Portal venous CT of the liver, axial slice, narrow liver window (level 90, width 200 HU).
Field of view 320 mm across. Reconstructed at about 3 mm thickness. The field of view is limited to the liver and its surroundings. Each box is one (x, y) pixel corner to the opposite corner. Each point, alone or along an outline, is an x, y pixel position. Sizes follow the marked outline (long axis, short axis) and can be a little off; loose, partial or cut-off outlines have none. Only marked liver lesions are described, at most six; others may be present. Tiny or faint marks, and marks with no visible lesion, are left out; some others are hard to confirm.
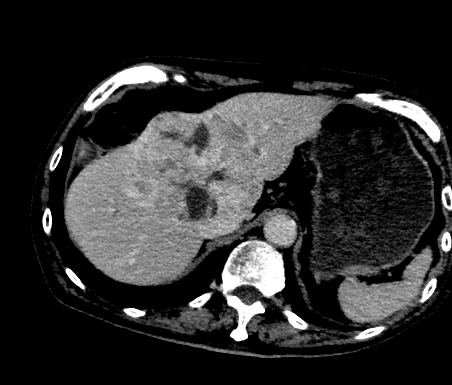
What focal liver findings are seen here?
This slice shows a large mass lesion with heterogeneous enhancement in the liver.
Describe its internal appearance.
It is partially enhancing, ranging from about 25 to 120 HU. It may consist of adjoining lesions.
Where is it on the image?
Position: (191, 158).